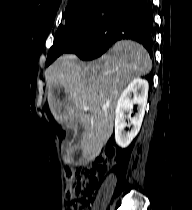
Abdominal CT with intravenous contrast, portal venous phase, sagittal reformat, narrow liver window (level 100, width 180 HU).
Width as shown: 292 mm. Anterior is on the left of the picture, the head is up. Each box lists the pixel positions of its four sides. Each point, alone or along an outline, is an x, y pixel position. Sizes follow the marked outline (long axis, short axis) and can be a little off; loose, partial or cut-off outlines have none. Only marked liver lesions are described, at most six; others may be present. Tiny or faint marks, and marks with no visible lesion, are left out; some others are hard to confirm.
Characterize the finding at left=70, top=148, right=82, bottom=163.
Hypoattenuating lesion in the right liver lobe, about 2.4 x 1.9 cm. It is hypoattenuating to the liver parenchyma by about 35 HU (60 versus 95 HU).
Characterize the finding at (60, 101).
Lobulated hypoattenuating lesion in the liver. It measures about 80 HU against about 105 HU in the liver around it. It may consist of adjoining lesions.
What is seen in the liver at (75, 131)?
Hypoattenuating mass in the liver. It is hypoattenuating to the liver parenchyma by about 30 HU (70 versus 100 HU). It may consist of adjoining lesions.